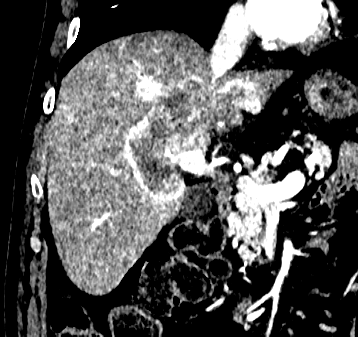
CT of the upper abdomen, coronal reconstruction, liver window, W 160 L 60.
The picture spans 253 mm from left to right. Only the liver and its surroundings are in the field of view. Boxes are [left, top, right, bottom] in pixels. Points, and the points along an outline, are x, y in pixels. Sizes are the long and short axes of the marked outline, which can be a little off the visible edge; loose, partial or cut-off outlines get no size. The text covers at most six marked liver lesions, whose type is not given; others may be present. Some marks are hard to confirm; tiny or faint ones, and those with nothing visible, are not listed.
Findings: A large hypoattenuating mass lesion is seen in the liver. Its attenuation is about 65 HU; the adjacent liver is about 95 HU. Its attenuation is heterogeneous, from about 25 to 115 HU. It could be a cluster of lesions or two adjacent lesions that have merged. It lies at (183, 124).
Summary: Large hypoattenuating mass lesion in the liver.